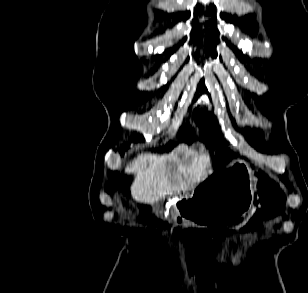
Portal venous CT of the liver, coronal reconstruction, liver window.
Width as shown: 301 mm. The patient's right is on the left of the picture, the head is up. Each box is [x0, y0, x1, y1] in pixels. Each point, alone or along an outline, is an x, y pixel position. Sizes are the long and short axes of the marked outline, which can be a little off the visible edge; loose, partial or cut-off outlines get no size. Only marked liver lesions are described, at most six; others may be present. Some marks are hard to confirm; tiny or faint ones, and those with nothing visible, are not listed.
There is a hypoattenuating lesion mainly in the left lobe. It measures about 90 HU against about 110 HU in the liver around it. Position: (183, 159).